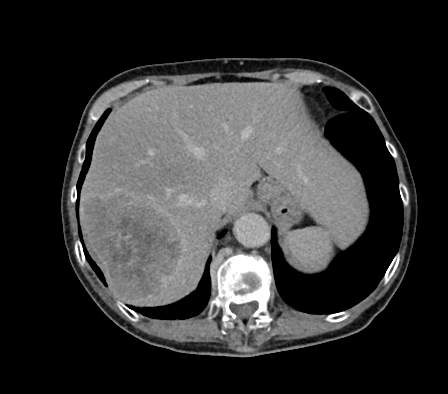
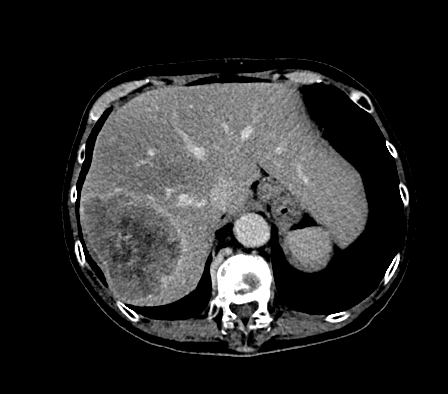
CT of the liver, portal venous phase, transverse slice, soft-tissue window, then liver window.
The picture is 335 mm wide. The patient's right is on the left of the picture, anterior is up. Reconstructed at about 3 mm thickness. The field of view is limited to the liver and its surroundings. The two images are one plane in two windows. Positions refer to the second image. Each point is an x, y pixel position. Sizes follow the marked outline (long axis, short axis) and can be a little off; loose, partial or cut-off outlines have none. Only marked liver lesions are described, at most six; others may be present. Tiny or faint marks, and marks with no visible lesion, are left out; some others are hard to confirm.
Description: This slice shows an ovoid hypoattenuating, poorly enhancing mass in the right liver lobe, abutting the liver capsule, about 86 x 60 mm. It measures about 55 HU against about 85 HU in the liver around it.
Conclusion: Ovoid hypoattenuating, poorly enhancing mass, 8.6 cm, in the right liver lobe.